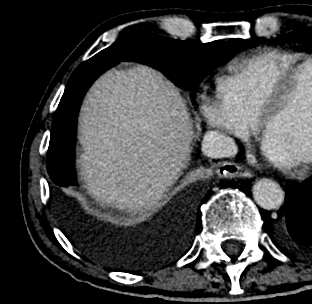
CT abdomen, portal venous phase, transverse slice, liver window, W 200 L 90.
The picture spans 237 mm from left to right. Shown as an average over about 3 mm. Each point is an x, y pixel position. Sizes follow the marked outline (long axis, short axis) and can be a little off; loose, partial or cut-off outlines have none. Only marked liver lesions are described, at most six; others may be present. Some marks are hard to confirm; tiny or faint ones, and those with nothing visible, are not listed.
{"findings": "No marked lesion here. Liver attenuation is about 105 HU."}